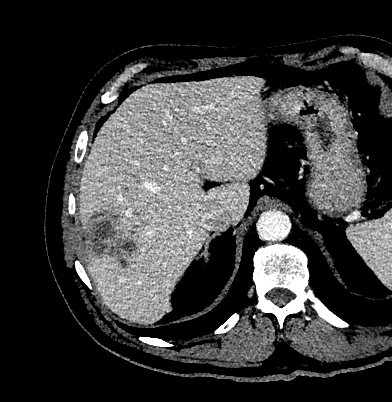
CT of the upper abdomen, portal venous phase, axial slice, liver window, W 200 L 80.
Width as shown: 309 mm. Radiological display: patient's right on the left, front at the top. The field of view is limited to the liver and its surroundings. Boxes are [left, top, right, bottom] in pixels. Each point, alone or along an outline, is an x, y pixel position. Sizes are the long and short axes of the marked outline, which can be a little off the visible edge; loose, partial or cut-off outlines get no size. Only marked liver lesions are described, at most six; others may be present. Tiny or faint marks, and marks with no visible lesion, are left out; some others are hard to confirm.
Description: There is a hypoattenuating mass lesion in the right lobe. It is hypoattenuating to the liver parenchyma by about 40 HU (65 versus 105 HU). Location on the image: (102, 236).
Conclusion: Hypoattenuating mass lesion in the right lobe on this slice.